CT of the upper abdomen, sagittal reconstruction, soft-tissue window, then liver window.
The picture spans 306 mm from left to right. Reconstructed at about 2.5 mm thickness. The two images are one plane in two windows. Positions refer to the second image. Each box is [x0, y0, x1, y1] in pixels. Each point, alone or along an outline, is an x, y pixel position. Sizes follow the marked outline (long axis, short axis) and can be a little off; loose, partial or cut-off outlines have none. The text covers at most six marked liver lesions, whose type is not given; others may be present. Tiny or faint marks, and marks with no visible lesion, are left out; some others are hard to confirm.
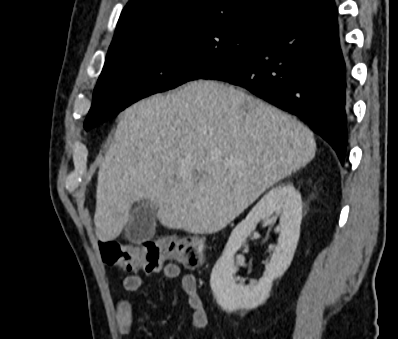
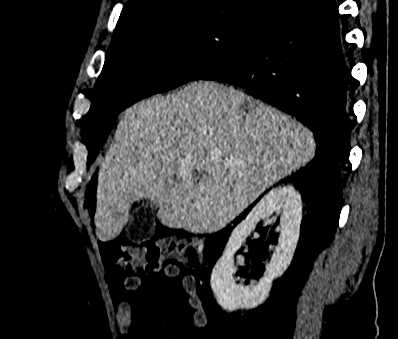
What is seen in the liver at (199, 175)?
Round hypoattenuating lesion in the right liver lobe, about 12 by 11 mm. It measures about 60 HU against about 90 HU in the liver around it.
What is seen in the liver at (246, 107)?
Hypoattenuating lesion in the right hepatic lobe, about 9 mm.